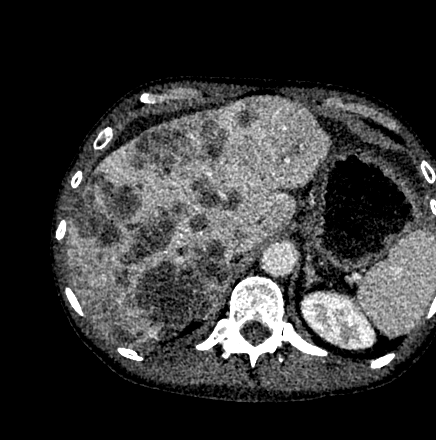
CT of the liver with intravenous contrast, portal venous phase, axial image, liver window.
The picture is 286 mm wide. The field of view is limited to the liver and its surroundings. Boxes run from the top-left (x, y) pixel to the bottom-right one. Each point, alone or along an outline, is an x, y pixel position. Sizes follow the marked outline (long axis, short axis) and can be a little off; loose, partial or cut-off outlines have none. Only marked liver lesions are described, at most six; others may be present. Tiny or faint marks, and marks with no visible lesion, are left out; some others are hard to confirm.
There are at least six marked areas on this slice; they are parts of at least two liver lesions. (1a) Large lobulated hypoattenuating part mainly in the right lobe, at (167, 297). (1b) Large hypoattenuating part in the liver, at (166, 146). (1c) Hypoattenuating part, 4.9 x 4.7 cm overall, in the right liver lobe, within (70, 175) to (139, 247). (1d) Hypoattenuating, poorly enhancing part mostly in the right hepatic lobe, 6.0 x 2.4 cm overall, outline 176,203 184,204 193,214 203,214 208,221 207,227 202,230 193,230 189,224 189,219 183,217 175,223 166,245 155,252 146,263 127,262 124,253 133,228 156,218 166,217 170,208. (1e) Lobulated hypoattenuating part in the liver, 3.4 x 1.5 cm overall, within (192, 179) to (240, 210). (2) Round hypoattenuating lesion, in the left liver lobe, at (247, 117). It is larger on the slices above. Part 1a's attenuation is about 55 HU; the adjacent liver is about 100 HU. It is partially enhancing, ranging from about 25 to 100 HU. It may consist of adjoining lesions.